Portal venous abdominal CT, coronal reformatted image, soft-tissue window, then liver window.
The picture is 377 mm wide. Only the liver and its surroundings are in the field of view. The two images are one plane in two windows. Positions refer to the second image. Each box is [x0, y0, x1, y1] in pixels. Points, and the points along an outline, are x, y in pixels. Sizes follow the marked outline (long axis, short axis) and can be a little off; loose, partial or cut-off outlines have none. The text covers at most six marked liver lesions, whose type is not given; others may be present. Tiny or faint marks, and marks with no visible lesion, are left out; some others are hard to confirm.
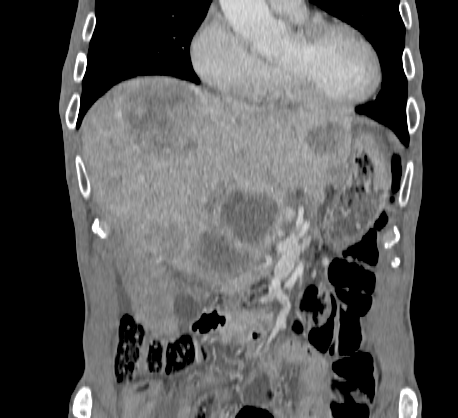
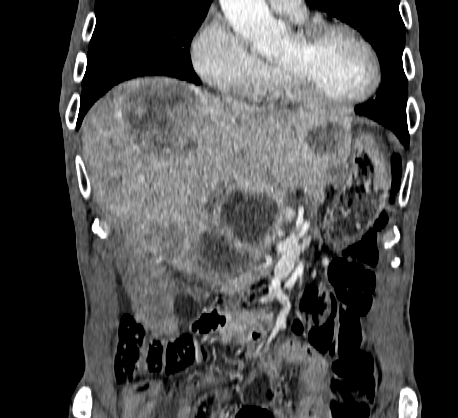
FINDINGS: There are six marked areas on this plane; they are parts of three liver lesions. (1) 7.6 x 6.6 cm hypoattenuating lesion in the liver, outline 146,80 160,80 161,83 175,80 176,83 188,85 199,97 204,121 197,131 194,150 168,157 147,155 134,143 129,131 123,130 122,92 145,83. (2a) Large poorly enhancing, hypoattenuating part, in the liver, at (250, 218). (2b) 4.6 x 3.4 cm hypoattenuating, poorly enhancing part in the liver, outline 208,229 219,229 222,234 225,234 227,240 236,251 248,255 249,259 245,269 240,269 239,271 236,269 212,269 211,271 205,271 202,269 199,257 199,246 202,234 204,234. (3a) 3.5 x 3.3 cm round hypoattenuating part in the left hepatic lobe, outline 326,119 332,119 333,122 339,122 344,126 346,131 344,136 344,152 339,157 334,157 333,160 326,160 325,157 317,157 314,155 314,153 309,150 305,140 309,129 312,129 313,126 316,126 320,122 325,122. (2c) Hypoattenuating part, in the right liver lobe, at (170, 238). (3b) Rounded hypoattenuating part, 2.1 x 1.8 cm, in the left lobe, outline 330,163 341,163 342,165 345,165 346,168 348,168 348,177 345,184 335,184 334,181 328,179 326,170 329,167. Lesion 1 is hypoattenuating to the liver parenchyma by about 30 HU (65 versus 95 HU).
Conclusion: Multiple liver lesions in both lobes. All are hypoattenuating to the liver.